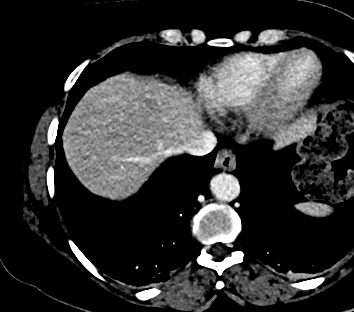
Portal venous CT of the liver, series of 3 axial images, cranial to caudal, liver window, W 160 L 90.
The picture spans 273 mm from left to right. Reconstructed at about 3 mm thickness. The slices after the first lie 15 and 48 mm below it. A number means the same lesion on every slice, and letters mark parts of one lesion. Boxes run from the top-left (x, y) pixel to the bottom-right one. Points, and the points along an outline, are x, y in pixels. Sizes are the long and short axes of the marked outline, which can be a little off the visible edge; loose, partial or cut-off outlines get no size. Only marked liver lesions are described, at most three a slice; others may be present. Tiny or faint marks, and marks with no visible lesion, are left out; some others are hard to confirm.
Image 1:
No liver lesion is outlined on this slice. Liver attenuation is about 100 HU.
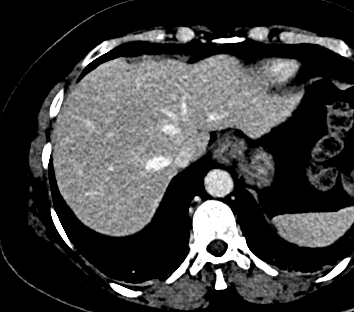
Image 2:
No liver lesion is outlined on this slice. Liver attenuation is about 100 HU.
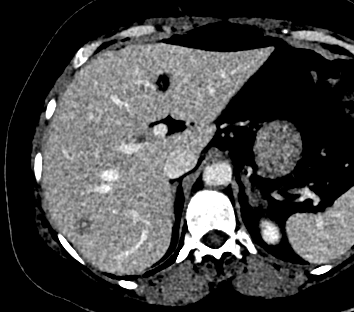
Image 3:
(1) Round hypoattenuating focal lesion in the right liver lobe, toward the back, about 14 x 13 mm. Its attenuation is about 75 HU; the adjacent liver is about 100 HU. Its bounding box is (75, 217) to (91, 234).
IMPRESSION: One marked liver lesion is seen on these slices in the right lobe. It is 1.4 x 1.4 x 1.3 cm in extent (transverse x anteroposterior x craniocaudal), about 1.1 mL.